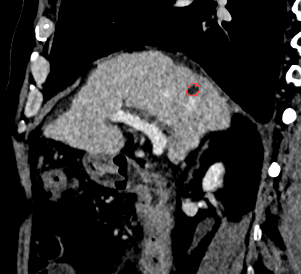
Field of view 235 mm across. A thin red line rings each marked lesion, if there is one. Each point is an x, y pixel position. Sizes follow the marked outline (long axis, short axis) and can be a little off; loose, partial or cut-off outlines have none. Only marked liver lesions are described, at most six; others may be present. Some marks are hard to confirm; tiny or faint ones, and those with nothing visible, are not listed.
CT of the liver with intravenous contrast, portal venous phase, sagittal reconstruction, liver window, W 200 L 80.
On this image: There is a hypoattenuating lesion in the liver, measuring about 1.0 x 0.8 cm. It is hypoattenuating to the liver parenchyma by about 85 HU (10 versus 95 HU). It is well circumscribed.
Impression: Hypoattenuating lesion, 1.0 cm, in the liver.